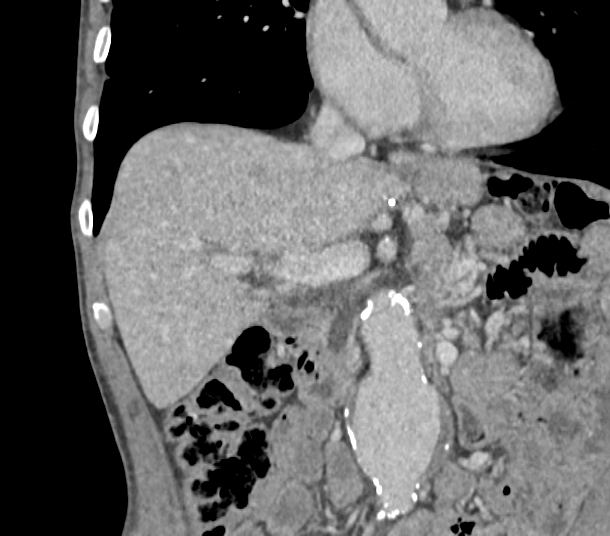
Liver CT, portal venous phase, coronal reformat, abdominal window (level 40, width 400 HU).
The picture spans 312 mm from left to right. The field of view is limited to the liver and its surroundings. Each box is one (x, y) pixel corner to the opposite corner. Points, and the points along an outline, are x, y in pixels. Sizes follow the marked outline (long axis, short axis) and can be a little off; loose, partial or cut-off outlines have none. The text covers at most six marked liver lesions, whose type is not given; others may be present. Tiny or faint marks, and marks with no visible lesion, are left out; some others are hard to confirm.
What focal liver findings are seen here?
This plane shows a hypoattenuating focal lesion in the liver, about 9 by 7 mm.
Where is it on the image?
Location on the image: (251, 164) to (267, 177).